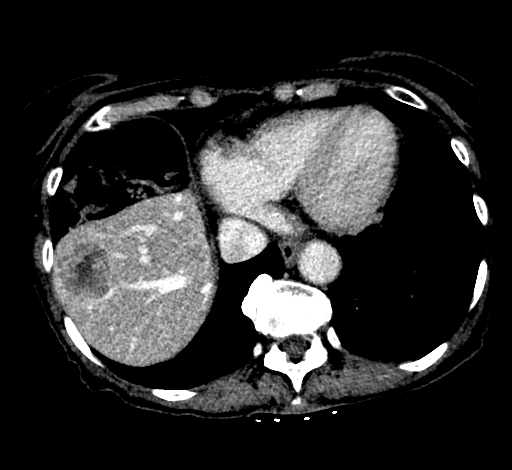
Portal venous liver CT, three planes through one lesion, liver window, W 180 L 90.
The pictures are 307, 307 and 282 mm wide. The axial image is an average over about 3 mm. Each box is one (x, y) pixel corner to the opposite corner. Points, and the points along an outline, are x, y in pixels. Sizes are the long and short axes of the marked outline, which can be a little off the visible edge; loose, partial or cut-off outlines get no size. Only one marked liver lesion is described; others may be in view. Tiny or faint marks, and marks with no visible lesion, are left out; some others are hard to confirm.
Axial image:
There is a hypoattenuating lesion in the right hepatic lobe, measuring about 3.4 x 3.2 cm. It measures about 75 HU against about 110 HU in the liver around it. It shows heterogeneous contrast enhancement, from about 40 to 105 HU. Outline: 79,244 93,244 105,252 108,266 108,289 100,296 73,293 64,286 59,276 60,260.
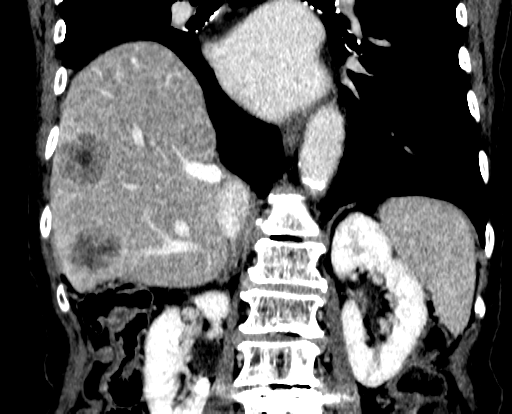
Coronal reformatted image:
3.2 x 2.9 cm. Its edge follows 81,133 90,133 91,135 94,135 98,140 104,143 108,152 107,161 101,176 97,181 88,182 87,184 80,184 69,177 63,176 58,164 61,145 65,142 74,140.
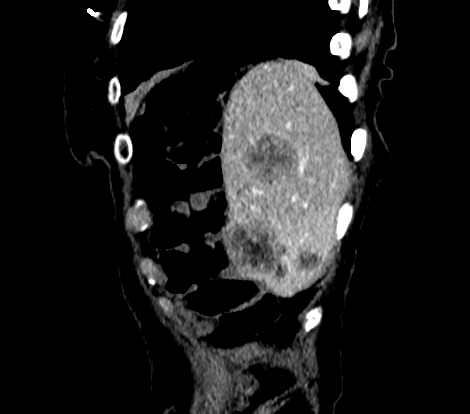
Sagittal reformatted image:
3.2 x 2.9 cm. Its outline runs through 263,135 273,135 274,137 281,138 294,148 296,166 289,176 278,177 272,182 263,182 257,179 247,166 244,159 247,148.
IMPRESSION: The lesion is 3.1 x 3.2 x 3.1 cm in extent (transverse x anteroposterior x craniocaudal), about 15 mL.